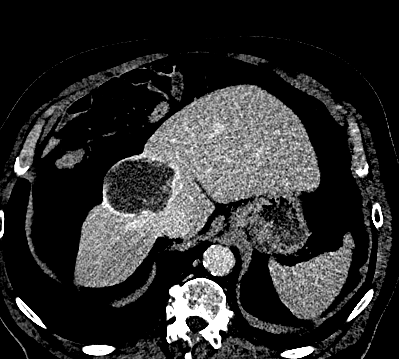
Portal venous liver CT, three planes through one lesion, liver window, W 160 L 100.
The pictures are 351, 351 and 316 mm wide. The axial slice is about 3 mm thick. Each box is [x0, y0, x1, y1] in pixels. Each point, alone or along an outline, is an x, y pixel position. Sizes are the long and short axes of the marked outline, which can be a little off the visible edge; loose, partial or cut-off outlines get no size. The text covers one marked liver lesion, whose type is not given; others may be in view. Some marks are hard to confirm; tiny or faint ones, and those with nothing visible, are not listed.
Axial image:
A poorly enhancing, hypoattenuating mass lesion is seen in the liver, subcapsular; it measures about 64 by 50 mm on this slice. It is hypoattenuating to the liver parenchyma by about 80 HU (45 versus 125 HU). It is well circumscribed. Its bounding box is [105, 159, 173, 212].
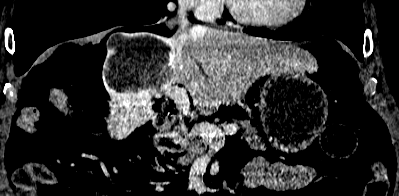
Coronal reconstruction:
65 by 64 mm. It lies within [104, 34, 170, 95].
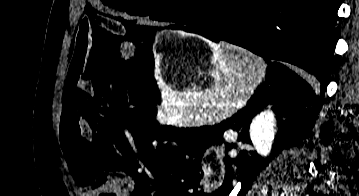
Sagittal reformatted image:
65 by 51 mm. It lies within [156, 31, 213, 95].
IMPRESSION: The lesion is 6.2 x 5.5 x 6.1 cm in extent (transverse x anteroposterior x craniocaudal), about 96 mL.